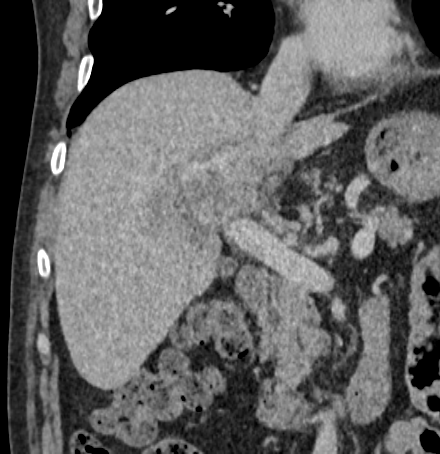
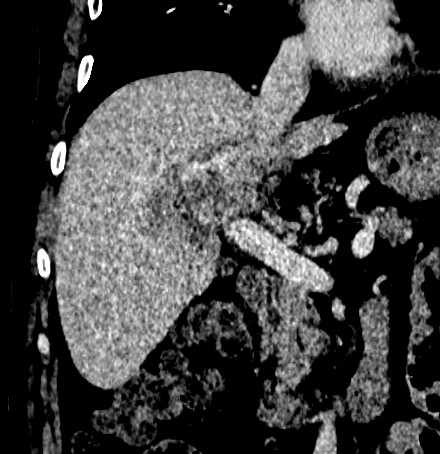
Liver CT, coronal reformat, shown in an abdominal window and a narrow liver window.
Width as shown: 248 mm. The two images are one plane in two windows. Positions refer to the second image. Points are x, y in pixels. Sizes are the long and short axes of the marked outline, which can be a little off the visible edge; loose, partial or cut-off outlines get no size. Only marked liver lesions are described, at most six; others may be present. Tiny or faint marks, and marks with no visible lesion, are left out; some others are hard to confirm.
On this image: This plane shows two marked areas that join into one lesion outside it. (1a) Large lobulated hypoattenuating part, in the liver, at (200, 193). (1b) Hypoattenuating part, in the liver, at (280, 160). Part 1a is hypoattenuating to the liver parenchyma by about 25 HU (70 versus 95 HU). Its attenuation is heterogeneous, from about 35 to 105 HU. It could be a cluster of lesions or two adjacent lesions that have merged.